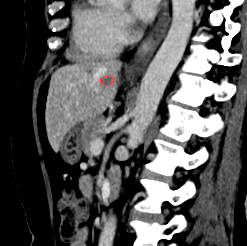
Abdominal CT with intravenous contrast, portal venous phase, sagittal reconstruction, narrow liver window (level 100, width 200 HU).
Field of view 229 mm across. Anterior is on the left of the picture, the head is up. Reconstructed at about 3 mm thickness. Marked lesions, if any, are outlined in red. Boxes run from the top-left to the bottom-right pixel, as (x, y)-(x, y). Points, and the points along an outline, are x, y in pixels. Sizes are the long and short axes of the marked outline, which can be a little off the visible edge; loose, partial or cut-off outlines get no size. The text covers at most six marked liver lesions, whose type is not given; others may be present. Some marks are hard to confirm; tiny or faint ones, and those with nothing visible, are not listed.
On this image: An oval hypoattenuating lesion is seen in the liver; it measures about 1.1 x 0.8 cm on this plane. It measures about 80 HU against about 115 HU in the liver around it.
IMPRESSION: Oval hypoattenuating lesion in the liver, up to 1.1 cm here.